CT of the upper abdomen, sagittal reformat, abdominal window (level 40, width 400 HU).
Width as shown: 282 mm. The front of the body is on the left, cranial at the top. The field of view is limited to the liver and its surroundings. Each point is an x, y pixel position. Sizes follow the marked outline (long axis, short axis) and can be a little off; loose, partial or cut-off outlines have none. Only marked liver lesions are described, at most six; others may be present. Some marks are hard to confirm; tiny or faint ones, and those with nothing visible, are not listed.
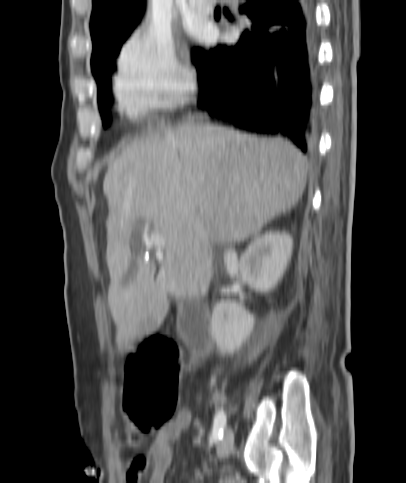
Findings: Hypoattenuating lesion in the liver, subcapsular. Its attenuation is about 50 HU; the adjacent liver is about 80 HU. Position: (146, 326).
Summary: Hypoattenuating lesion in the liver on this plane.